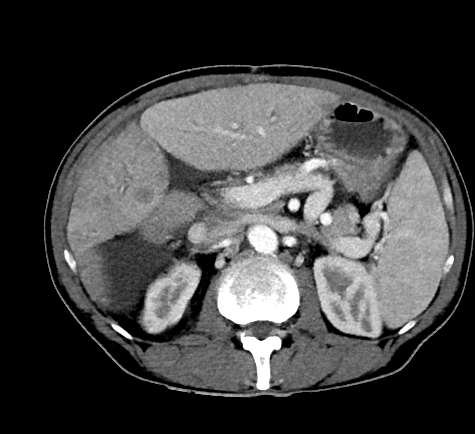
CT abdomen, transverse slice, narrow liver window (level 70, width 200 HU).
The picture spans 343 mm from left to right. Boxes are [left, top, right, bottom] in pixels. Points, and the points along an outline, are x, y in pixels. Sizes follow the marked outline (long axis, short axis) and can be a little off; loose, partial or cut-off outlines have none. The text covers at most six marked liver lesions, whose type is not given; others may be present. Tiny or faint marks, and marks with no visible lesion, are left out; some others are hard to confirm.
Description: This slice shows a mildly hypoattenuating lesion in the right liver lobe, about 15 x 12 mm. Its attenuation is about 65 HU; the adjacent liver is about 80 HU. Location on the image: [134, 187, 153, 202].
Conclusion: Mildly hypoattenuating lesion in the right liver lobe, 1.5 cm on this slice.